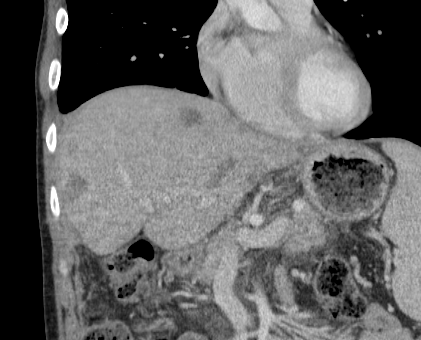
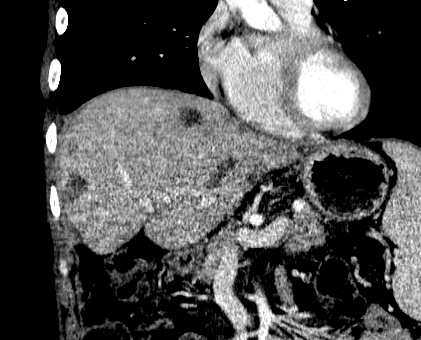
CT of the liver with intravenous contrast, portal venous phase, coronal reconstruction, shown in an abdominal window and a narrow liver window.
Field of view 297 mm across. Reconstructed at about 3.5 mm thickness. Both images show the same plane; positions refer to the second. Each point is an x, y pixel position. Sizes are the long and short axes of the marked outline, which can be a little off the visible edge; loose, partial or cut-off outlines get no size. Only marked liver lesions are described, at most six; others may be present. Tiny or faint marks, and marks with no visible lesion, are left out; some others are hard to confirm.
FINDINGS: This plane shows at least two marked liver lesions. (1) 20 x 16 mm hypoattenuating, poorly enhancing focal lesion in the liver, at (76, 185). (2) 18 x 15 mm poorly enhancing, hypoattenuating focal lesion in the liver, at (190, 117). Lesion 1 is hypoattenuating to the liver parenchyma by about 40 HU (55 versus 95 HU).
Conclusion: Multiple liver lesions, up to 2.0 cm here.